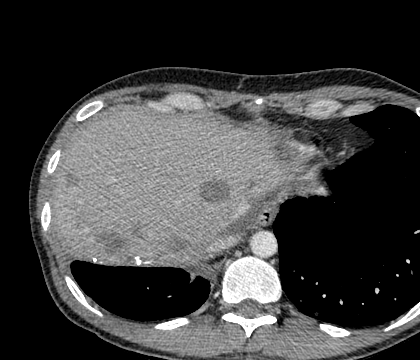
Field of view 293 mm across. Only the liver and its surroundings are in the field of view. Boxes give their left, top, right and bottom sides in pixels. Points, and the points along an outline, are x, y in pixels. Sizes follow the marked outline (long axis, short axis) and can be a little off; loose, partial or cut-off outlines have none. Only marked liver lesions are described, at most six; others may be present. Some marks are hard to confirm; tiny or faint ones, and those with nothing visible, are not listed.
Liver CT, transverse slice, soft-tissue window, W 400 L 50.
This slice shows at least four marked liver lesions. (1) Hypoattenuating mass in the right hepatic lobe, posteriorly, at (114, 244). (2) 2.1 x 1.7 cm hypoattenuating lesion in the liver, outline (213, 179) (221, 180) (229, 187) (229, 195) (224, 201) (208, 202) (200, 195) (200, 187) (205, 182). (3) Hypoattenuating lesion in the right hepatic lobe, posteriorly, at (175, 243). This slice passes near its lower end. (4) 1.0 x 0.8 cm rounded hypoattenuating lesion in the right liver lobe, outline (68, 173) (73, 174) (77, 178) (78, 181) (76, 184) (67, 184) (66, 175). Lesion 1 is hypoattenuating to the liver parenchyma by about 40 HU (45 versus 85 HU). Its outline is notched, as when neighboring lesions touch.